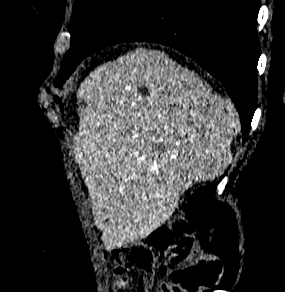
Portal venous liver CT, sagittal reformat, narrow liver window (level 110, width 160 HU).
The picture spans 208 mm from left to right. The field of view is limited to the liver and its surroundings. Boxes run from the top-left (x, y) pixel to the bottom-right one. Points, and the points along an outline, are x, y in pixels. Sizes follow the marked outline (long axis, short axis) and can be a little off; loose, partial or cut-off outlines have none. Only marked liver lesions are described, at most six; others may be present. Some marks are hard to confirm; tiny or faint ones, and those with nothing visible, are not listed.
- Findings: This plane shows two marked liver lesions. (1) Hypoattenuating lesion, 9 mm, in the right hepatic lobe, outline 142,85 147,86 149,90 147,95 140,94 139,88. (2) 7 mm hypoattenuating focal lesion in the right hepatic lobe, outline 157,144 162,144 164,150 156,150 155,147. At this size, lesion 1 is too small to characterize.
- Impression: Multiple liver lesions in the right lobe, up to 9 mm here.